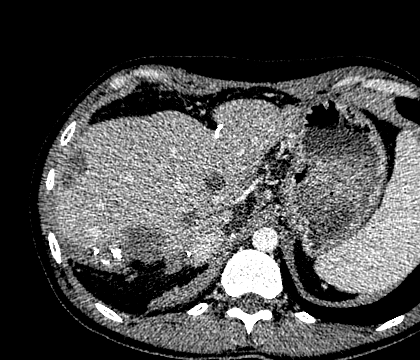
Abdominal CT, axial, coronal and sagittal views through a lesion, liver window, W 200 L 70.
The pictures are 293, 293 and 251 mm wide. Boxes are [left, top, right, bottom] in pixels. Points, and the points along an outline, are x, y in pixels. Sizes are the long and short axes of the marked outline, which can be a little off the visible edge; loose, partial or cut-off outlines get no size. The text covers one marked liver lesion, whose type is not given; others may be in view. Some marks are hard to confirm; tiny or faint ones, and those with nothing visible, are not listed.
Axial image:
An ovoid hypoattenuating lesion is seen in the right lobe; it measures about 28 by 16 mm on this slice. Its attenuation is about 50 HU; the adjacent liver is about 90 HU. Outline: 79,149 85,156 86,169 75,177 72,184 65,186 60,180 60,175 64,169 65,160 68,154.
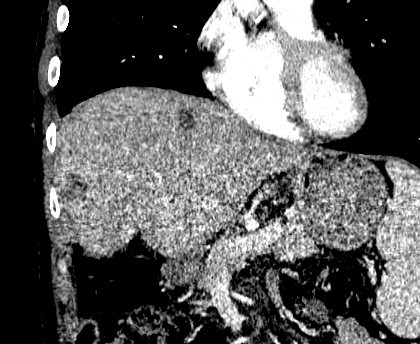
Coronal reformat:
20 by 15 mm. Its edge follows 71,174 78,174 82,176 85,181 86,188 68,200 67,198 63,197 62,191 69,175.
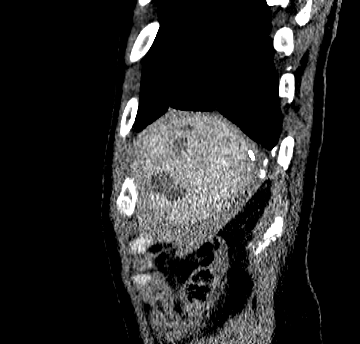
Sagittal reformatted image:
26 by 16 mm. Its outline runs through 158,172 166,172 171,176 175,184 184,186 185,191 182,197 170,200 164,194 157,193 153,190 150,184 150,179 152,175 157,174.
Impression: The lesion is 2.0 x 2.6 x 2.0 cm in extent (transverse x anteroposterior x craniocaudal), about 3.8 mL.